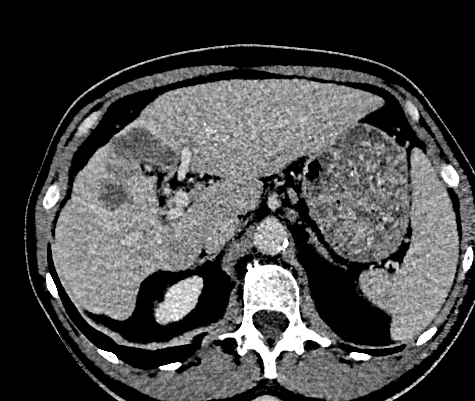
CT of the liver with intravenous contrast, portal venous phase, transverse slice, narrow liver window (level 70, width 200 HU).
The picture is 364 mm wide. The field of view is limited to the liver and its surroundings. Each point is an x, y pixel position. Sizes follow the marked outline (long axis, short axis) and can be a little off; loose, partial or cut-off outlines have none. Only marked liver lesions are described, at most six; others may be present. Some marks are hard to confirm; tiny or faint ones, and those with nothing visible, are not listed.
- Findings: This slice shows two marked areas that join into one lesion outside it. (1a) Poorly enhancing, hypoattenuating part, mainly in the right lobe, at (137, 144). This slice passes near its lower end. (1b) Poorly enhancing, hypoattenuating part in the right hepatic lobe, at (112, 194). It is larger on the slices above.
- Appearance: Part 1a measures about 50 HU against about 95 HU in the liver around it. It may consist of adjoining lesions.